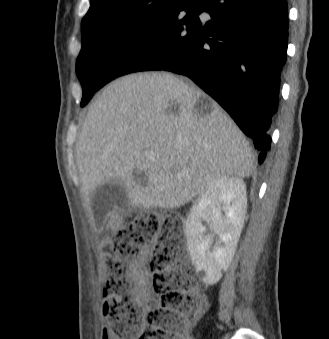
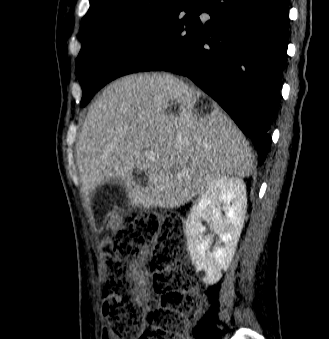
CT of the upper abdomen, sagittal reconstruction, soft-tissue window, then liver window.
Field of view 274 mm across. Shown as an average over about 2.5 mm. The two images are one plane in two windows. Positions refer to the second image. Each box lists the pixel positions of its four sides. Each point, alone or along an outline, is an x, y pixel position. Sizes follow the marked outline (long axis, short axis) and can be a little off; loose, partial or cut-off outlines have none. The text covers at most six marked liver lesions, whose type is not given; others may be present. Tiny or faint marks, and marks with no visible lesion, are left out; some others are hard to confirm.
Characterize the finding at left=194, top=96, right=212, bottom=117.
Hypoattenuating lesion in the right lobe, subcapsular, about 19 by 16 mm. Its attenuation is about 30 HU; the adjacent liver is about 85 HU. Its margin is well defined.
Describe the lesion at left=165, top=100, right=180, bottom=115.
Rounded hypoattenuating lesion in the liver, about 15 by 14 mm. Its attenuation is about 50 HU; the adjacent liver is about 95 HU.
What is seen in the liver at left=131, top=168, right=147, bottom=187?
Oval hypoattenuating focal lesion in the liver, about 18 by 14 mm. It measures about 40 HU against about 85 HU in the liver around it.